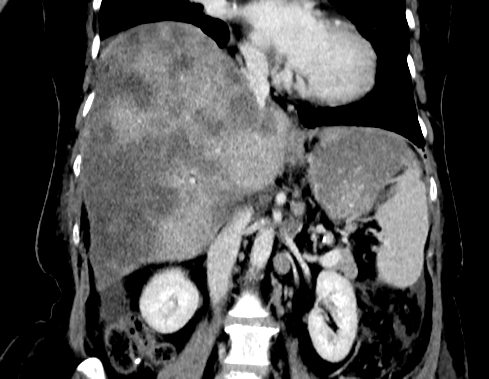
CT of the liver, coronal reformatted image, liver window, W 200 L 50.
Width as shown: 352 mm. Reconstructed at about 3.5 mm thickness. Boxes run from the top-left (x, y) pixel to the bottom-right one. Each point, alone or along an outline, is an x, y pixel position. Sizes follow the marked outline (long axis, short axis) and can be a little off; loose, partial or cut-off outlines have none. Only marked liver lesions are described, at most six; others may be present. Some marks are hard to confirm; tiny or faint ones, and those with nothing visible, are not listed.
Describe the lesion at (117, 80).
Large hypoattenuating lesion mostly in the right hepatic lobe, subcapsular. It is hypoattenuating to the liver parenchyma by about 25 HU (35 versus 60 HU). It could be a cluster of lesions or two adjacent lesions that have merged.
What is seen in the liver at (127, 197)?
Large hypoattenuating mass mainly in the right lobe. It is hypoattenuating to the liver parenchyma by about 30 HU (35 versus 65 HU). It may consist of adjoining lesions.
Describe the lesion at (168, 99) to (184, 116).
Ovoid faintly hypoattenuating lesion in the right hepatic lobe, about 14 x 10 mm. It measures about 50 HU against about 65 HU in the liver around it.